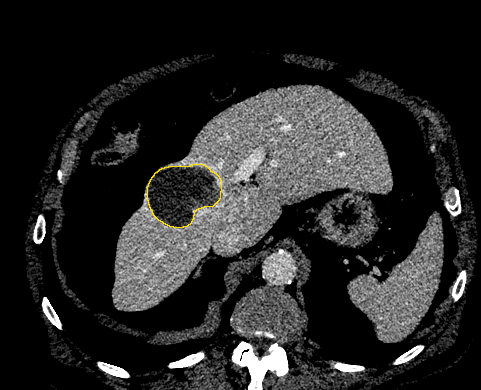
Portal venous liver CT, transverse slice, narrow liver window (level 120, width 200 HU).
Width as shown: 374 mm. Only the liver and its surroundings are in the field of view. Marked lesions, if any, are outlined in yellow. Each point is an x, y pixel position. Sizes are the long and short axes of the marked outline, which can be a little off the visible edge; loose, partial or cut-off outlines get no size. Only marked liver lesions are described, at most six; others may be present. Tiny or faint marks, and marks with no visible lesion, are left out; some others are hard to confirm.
FINDINGS: Hypoattenuating, poorly enhancing mass in the liver, about 5.8 x 4.7 cm. It is hypoattenuating to the liver parenchyma by about 85 HU (45 versus 130 HU). Its margin is well defined.
IMPRESSION: Hypoattenuating, poorly enhancing mass, 5.8 cm, in the liver.